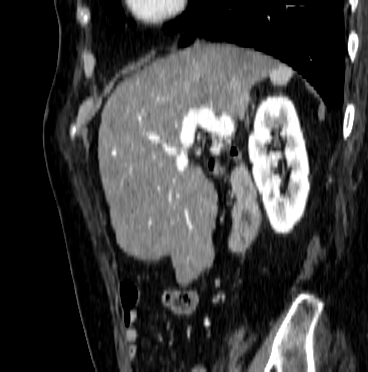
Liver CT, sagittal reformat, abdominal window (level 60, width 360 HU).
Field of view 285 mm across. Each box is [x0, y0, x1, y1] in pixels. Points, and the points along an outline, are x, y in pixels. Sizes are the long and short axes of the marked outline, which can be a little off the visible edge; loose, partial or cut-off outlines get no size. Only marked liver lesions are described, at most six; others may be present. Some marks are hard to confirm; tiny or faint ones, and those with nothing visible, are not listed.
Description: There is a hyperattenuating focal lesion in the liver, measuring about 17 x 13 mm. It is hyperattenuating to the liver parenchyma by about 60 HU (130 versus 70 HU). Its edge follows 278,66 290,66 290,69 293,70 293,73 289,74 288,80 285,81 285,84 278,84 278,81 275,80 275,74 273,73 273,70 277,70.
IMPRESSION: Hyperattenuating focal lesion in the liver, 1.7 cm on this plane.